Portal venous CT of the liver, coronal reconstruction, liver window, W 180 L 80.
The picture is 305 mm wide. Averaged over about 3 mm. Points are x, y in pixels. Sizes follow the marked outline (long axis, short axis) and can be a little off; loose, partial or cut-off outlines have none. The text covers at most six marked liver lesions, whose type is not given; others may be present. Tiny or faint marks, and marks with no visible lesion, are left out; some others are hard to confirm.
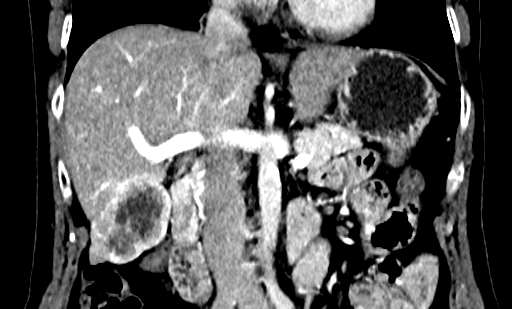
FINDINGS: A lesion with heterogeneous contrast enhancement is seen in the right hepatic lobe; it measures about 52 x 40 mm on this plane. It is partially enhancing, ranging from about 30 to 140 HU.
IMPRESSION: Lesion with heterogeneous contrast enhancement in the right hepatic lobe, up to 5.2 cm here.